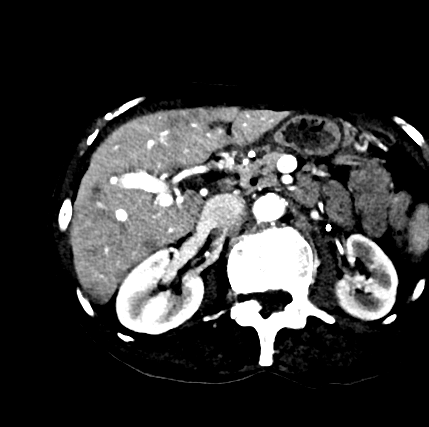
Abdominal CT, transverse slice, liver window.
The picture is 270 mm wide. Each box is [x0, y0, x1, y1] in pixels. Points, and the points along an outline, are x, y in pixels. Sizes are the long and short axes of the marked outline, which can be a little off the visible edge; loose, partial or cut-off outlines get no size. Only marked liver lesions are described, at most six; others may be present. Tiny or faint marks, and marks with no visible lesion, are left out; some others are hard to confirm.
Description: A hypoattenuating lesion is seen in the liver. This slice passes near its lower end. Location on the image: (96, 190).
IMPRESSION: Hypoattenuating lesion in the liver.